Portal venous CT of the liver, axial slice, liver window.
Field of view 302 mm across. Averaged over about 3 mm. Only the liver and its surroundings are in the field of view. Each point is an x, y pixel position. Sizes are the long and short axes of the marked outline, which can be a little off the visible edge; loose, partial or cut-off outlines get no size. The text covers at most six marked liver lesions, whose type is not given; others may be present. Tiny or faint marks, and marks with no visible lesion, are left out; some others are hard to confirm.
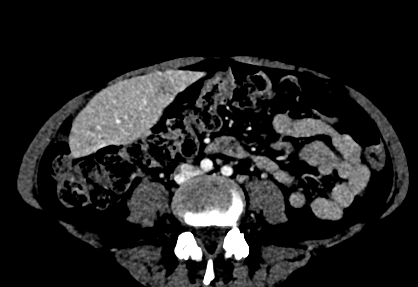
On this image: There is a hypoattenuating focal lesion in the liver. This slice passes near its lower end. Position: (163, 88).
Conclusion: Hypoattenuating focal lesion in the liver.